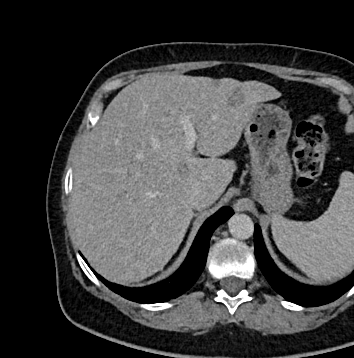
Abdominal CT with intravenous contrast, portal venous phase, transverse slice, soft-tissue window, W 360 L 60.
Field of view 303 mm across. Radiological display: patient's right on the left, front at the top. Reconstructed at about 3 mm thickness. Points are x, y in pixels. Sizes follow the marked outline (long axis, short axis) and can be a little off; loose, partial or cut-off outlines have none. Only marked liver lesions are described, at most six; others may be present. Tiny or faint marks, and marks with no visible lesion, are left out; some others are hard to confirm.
FINDINGS: At least three marked liver lesions are seen on this slice. (1) Hypoattenuating lesion, 18 by 14 mm, in the left lobe, at (237, 98). (2) 11 by 10 mm round hypoattenuating lesion in the liver, at (183, 170). (3) Hypoattenuating lesion in the left lobe, at (216, 83). Lesion 1 measures about 50 HU against about 80 HU in the liver around it.
Impression: Multiple liver lesions, up to 1.8 cm here. All are hypoattenuating to the liver.